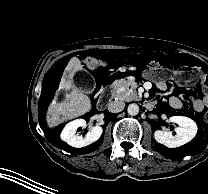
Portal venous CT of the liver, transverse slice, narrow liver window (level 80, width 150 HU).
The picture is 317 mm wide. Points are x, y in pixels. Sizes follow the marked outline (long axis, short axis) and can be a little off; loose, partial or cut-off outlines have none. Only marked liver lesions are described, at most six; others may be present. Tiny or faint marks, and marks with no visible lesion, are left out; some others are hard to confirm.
On this image: This slice shows at least three marked liver lesions. (1) 30 by 17 mm hypoattenuating, poorly enhancing mass in the right lobe, at (61, 95). (2) Hypoattenuating lesion, in the right hepatic lobe, at (67, 76). This slice passes near its lower end. (3) 6 mm hypoattenuating lesion in the right lobe, at (60, 116). Lesion 3 is too small to characterize. Lesion 1 measures about 45 HU against about 95 HU in the liver around it.
Summary: Multiple liver lesions in the right lobe. All are hypoattenuating to the liver.